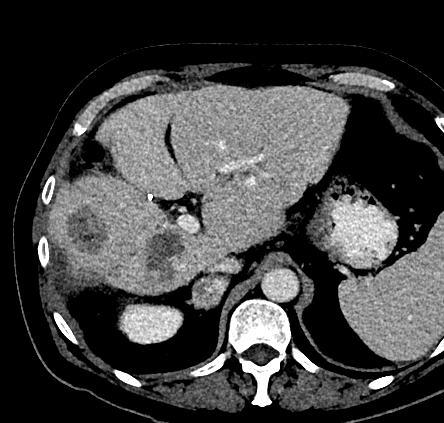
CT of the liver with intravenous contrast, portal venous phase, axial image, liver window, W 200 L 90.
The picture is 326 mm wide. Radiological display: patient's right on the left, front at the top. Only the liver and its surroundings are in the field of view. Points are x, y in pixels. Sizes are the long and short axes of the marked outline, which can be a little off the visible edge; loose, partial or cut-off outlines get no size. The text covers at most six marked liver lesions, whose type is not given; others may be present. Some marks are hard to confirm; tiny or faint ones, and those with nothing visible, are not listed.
{"findings": "One marked liver lesion appears as two separate parts on this slice. (1a) Large hypoattenuating part, in the right lobe, subcapsular, at (113, 298). (1b) 36 by 29 mm hypoattenuating part in the right lobe, at (86, 229)."}